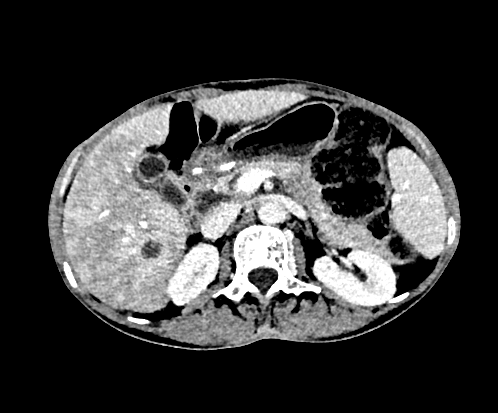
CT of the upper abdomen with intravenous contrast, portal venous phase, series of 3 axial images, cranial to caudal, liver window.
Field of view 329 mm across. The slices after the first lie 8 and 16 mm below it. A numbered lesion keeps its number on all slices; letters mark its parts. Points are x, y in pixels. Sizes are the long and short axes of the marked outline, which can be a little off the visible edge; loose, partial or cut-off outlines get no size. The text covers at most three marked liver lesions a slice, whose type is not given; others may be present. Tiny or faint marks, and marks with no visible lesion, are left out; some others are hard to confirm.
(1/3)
(1) There is a hypoattenuating focal lesion in the right lobe, measuring about 13 by 12 mm. Its attenuation is about 30 HU; the adjacent liver is about 100 HU. It is well defined. Location on the image: (151, 249).
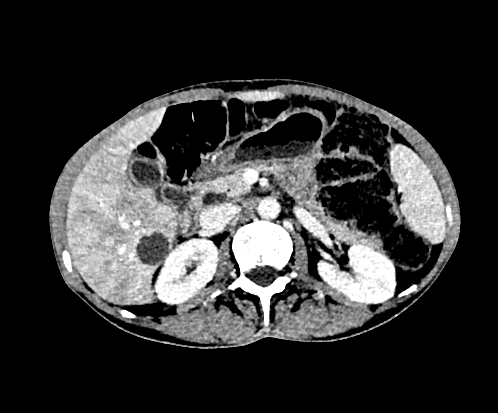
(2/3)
(1) There is a rounded hypoattenuating focal lesion in the right liver lobe, measuring about 22 by 20 mm. It measures about 25 HU against about 100 HU in the liver around it. It is well defined.
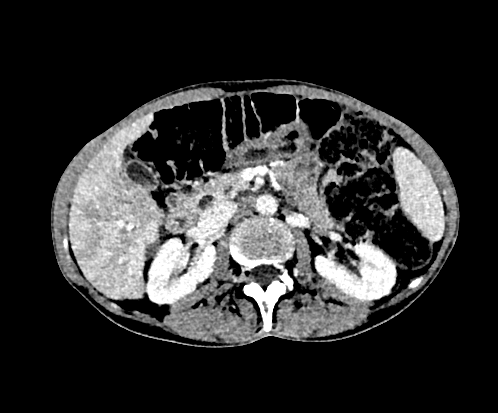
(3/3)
(1) This slice shows a hypoattenuating lesion in the right liver lobe. This slice passes near its lower end. Position: (150, 249).
Impression: These slices show one marked liver lesion in the right lobe.